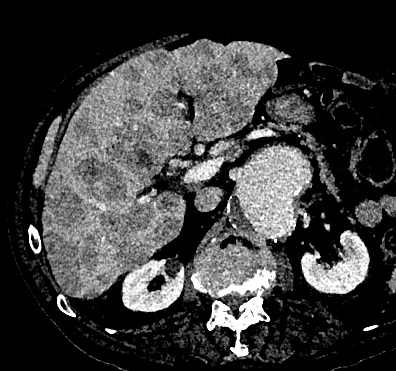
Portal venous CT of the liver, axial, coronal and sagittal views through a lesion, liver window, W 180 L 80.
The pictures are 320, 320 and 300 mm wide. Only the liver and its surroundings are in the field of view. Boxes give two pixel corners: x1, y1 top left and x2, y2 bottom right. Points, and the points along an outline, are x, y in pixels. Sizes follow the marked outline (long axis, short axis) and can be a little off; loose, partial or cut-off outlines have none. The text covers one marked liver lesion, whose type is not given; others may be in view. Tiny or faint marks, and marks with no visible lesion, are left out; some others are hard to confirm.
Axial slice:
Hypoattenuating lesion in the liver, about 16 by 13 mm. It is hypoattenuating to the liver parenchyma by about 30 HU (65 versus 95 HU). Location on the image: x1=125 y1=98 x2=143 y2=113.
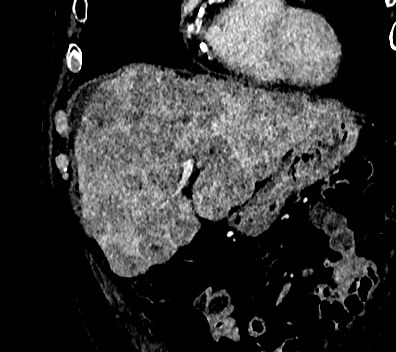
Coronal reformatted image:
16 by 14 mm. Its bounding box is x1=125 y1=173 x2=142 y2=191.
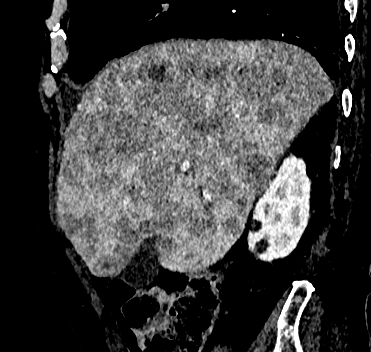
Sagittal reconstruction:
16 by 13 mm. Position: x1=98 y1=173 x2=113 y2=191.
Summary: The lesion spans 15 mm transverse, 13 mm anteroposterior and 15 mm craniocaudal, volume about 1.5 mL.